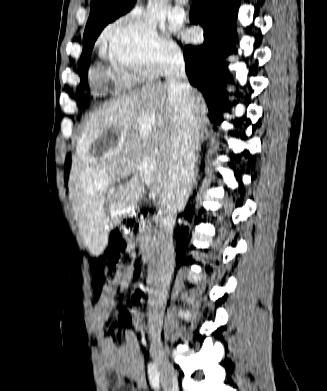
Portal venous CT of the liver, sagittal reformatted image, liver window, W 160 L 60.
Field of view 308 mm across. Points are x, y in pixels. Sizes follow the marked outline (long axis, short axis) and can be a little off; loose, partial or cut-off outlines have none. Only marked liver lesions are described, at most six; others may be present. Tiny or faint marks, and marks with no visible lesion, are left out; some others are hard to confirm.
Findings: This plane shows a poorly enhancing, hypoattenuating mass in the left liver lobe. Its attenuation is about 55 HU; the adjacent liver is about 95 HU. It lies at (107, 138).
Conclusion: Poorly enhancing, hypoattenuating mass in the left liver lobe.